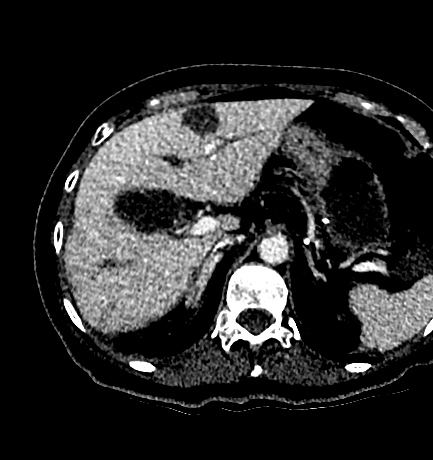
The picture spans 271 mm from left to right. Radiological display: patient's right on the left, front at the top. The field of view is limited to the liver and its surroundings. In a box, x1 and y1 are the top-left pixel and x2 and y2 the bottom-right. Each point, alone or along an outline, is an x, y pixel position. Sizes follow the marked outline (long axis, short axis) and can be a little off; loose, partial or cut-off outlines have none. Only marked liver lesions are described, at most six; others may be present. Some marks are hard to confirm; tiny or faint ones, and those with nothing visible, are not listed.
CT of the upper abdomen, portal venous phase, transverse slice, narrow liver window (level 110, width 180 HU).
Description: This slice shows two marked liver lesions. (1) Rounded hypoattenuating, poorly enhancing lesion, 23 x 20 mm, in the liver, outline 204,103 211,105 215,109 218,123 213,132 201,135 183,124 183,114 186,109 193,104. (2) Hypoattenuating lesion in the right hepatic lobe, at (115, 264). It is larger on the slices above. Lesion 1 is hypoattenuating to the liver parenchyma by about 85 HU (50 versus 135 HU). It is well defined.
Conclusion: Multiple liver lesions, up to 2.3 cm here.